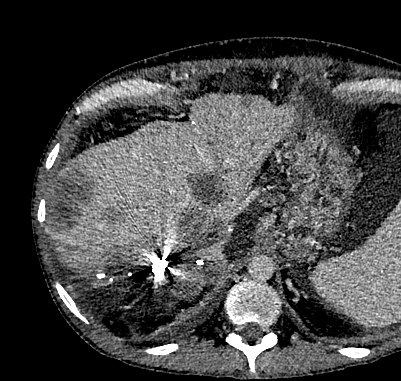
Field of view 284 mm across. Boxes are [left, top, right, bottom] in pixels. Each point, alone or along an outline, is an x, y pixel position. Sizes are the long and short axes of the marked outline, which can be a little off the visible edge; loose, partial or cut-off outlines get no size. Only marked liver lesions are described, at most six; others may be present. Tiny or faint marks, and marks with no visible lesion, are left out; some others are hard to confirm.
Portal venous liver CT, transverse slice, narrow liver window (level 70, width 200 HU).
There are five marked areas on this slice; they are parts of three liver lesions. (1a) Hypoattenuating, poorly enhancing part in the liver, at (208, 188). It is larger on the slices above. (2) 46 by 29 mm oval hypoattenuating, poorly enhancing lesion in the right hepatic lobe, outline 69,170 77,170 83,174 91,184 92,193 90,199 81,207 76,224 72,227 55,231 50,228 47,218 49,194 56,178. (1b) Lobulated hypoattenuating part, in the right lobe, toward the back, at (129, 257). It is larger on the slices above. (1c) Round hypoattenuating part in the right liver lobe, at (112, 216). It is larger on the slices above. (3) Hypoattenuating lesion in the left hepatic lobe, at (245, 101). This slice passes near its upper end. Part 1a measures about 45 HU against about 85 HU in the liver around it. It could be a cluster of lesions or two adjacent lesions that have merged.